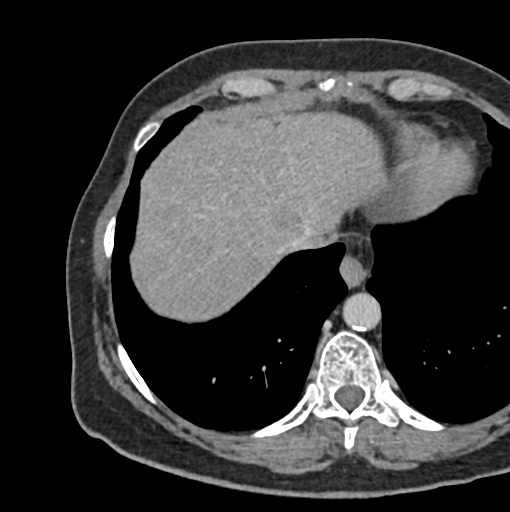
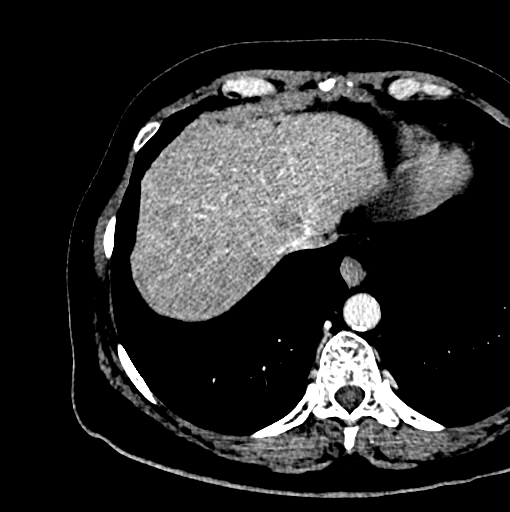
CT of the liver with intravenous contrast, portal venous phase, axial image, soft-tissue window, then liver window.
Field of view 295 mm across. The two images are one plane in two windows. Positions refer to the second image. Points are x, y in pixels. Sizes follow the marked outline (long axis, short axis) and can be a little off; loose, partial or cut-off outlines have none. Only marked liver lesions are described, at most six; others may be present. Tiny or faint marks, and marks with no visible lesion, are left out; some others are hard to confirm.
Ovoid hypoattenuating focal lesion in the liver, about 1.6 x 1.2 cm. It measures about 65 HU against about 85 HU in the liver around it. Position: (287, 220).